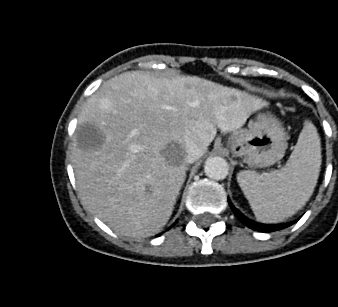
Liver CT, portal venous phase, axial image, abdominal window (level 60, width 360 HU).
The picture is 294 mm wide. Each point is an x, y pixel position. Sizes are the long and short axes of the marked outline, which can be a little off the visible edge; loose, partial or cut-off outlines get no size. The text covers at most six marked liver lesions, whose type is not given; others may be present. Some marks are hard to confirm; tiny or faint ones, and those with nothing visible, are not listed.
There are at least four marked areas on this slice; they are parts of at least three liver lesions. (1) Round hypoattenuating, poorly enhancing lesion, 28 by 25 mm, in the right lobe, at (89, 137). (2a) 24 by 22 mm round poorly enhancing, hypoattenuating part in the liver, at (174, 154). (2b) Hypoattenuating, poorly enhancing part, 10 by 10 mm, in the right hepatic lobe, at (148, 190). (3) Hypoattenuating focal lesion in the left hepatic lobe, at (233, 98). Lesion 1's attenuation is about 35 HU; the adjacent liver is about 90 HU.